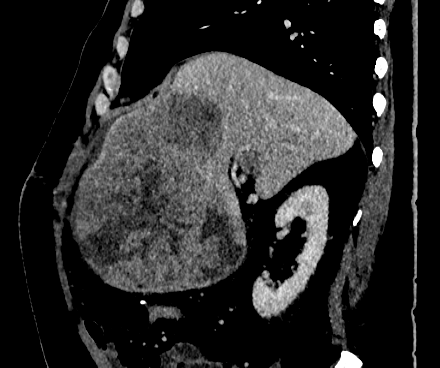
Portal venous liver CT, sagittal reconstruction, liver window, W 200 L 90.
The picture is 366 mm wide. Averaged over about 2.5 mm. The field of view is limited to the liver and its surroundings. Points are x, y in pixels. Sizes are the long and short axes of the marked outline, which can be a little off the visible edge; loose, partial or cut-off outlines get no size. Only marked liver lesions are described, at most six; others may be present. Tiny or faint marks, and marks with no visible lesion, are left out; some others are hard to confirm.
FINDINGS: A large hypoattenuating lesion is seen in the liver, subcapsular. Its attenuation is about 55 HU; the adjacent liver is about 95 HU. It enhances only in part, measuring from about 20 to 80 HU. Position: (150, 222).
Impression: Large hypoattenuating lesion in the liver on this plane.